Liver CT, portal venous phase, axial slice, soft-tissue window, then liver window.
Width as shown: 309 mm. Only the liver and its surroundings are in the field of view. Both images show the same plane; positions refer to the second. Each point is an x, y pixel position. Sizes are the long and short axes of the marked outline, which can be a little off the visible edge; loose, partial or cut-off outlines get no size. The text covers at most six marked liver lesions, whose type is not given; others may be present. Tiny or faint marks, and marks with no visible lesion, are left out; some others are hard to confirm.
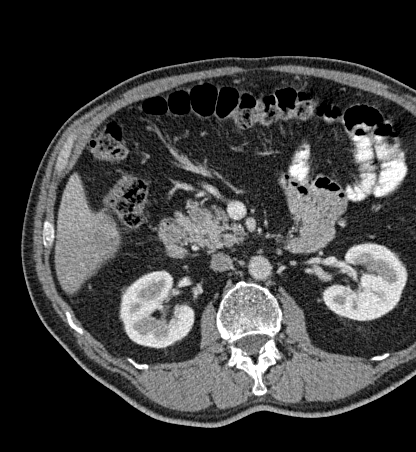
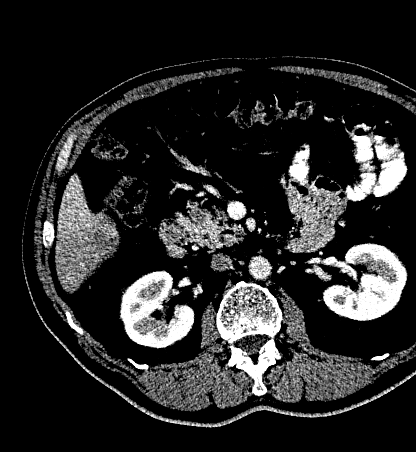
On this image: This slice shows a hypoattenuating lesion in the right liver lobe. It is larger on the slices above. It measures about 55 HU against about 75 HU in the liver around it. Position: (103, 239).
IMPRESSION: Hypoattenuating lesion in the right liver lobe.